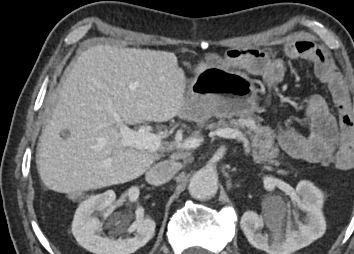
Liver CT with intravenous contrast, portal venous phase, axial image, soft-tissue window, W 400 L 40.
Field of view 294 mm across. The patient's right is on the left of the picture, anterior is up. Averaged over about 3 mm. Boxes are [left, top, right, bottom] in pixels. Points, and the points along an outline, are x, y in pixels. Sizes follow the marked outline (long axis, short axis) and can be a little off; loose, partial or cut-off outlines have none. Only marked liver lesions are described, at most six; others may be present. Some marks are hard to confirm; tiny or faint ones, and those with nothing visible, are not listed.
- Findings: There is a rounded hypoattenuating lesion in the right liver lobe, measuring about 10 by 9 mm.
- Appearance: Its attenuation is about 35 HU; the adjacent liver is about 100 HU. It is well defined.
- Position: [59, 129, 70, 139].
- Impression: Rounded hypoattenuating lesion in the right liver lobe, 1.0 cm on this slice.